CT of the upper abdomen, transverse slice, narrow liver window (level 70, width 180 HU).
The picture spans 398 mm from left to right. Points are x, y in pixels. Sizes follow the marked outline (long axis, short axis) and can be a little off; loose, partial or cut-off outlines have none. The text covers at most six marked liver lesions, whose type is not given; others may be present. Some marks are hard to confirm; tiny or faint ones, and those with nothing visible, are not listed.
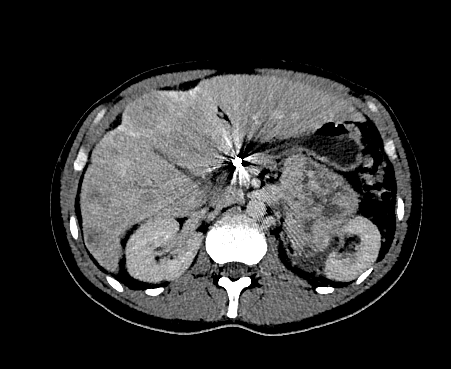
FINDINGS: At least three marked liver lesions are seen on this slice. (1) Mildly hypoattenuating lesion, in the liver, at (146, 115). (2) Rounded hypoattenuating lesion, 16 by 15 mm, in the right liver lobe, posteriorly, at (94, 236). (3) Oval hypoattenuating lesion in the right lobe, at (94, 194). It is larger on the slices below. Lesion 1's attenuation is about 80 HU; the adjacent liver is about 90 HU.
IMPRESSION: Multiple liver lesions. All are hypoattenuating to the liver.